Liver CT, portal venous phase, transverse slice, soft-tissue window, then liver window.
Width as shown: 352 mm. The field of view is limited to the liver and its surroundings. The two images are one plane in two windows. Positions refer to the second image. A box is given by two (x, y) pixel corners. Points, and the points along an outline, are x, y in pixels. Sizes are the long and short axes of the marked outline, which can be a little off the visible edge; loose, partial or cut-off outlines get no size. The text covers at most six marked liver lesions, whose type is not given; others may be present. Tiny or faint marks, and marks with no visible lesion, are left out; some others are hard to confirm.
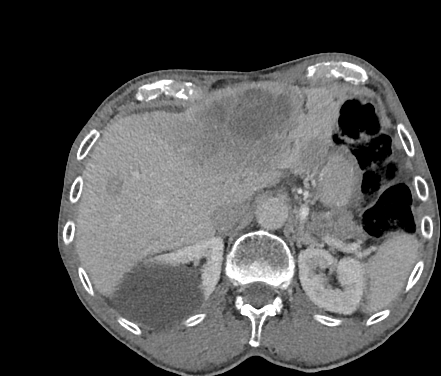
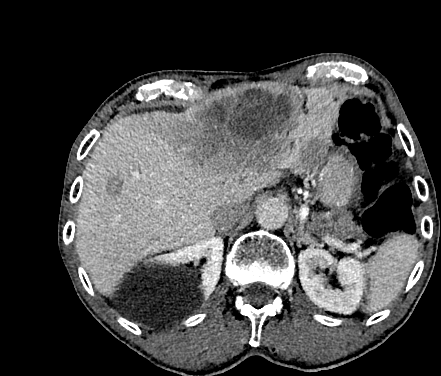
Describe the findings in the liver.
Three focal liver lesions are marked on this slice. (1) Large hypoattenuating, poorly enhancing lesion, mainly in the left lobe, at (238, 132). (2) 26 by 22 mm hypoattenuating lesion in the left hepatic lobe, within (300, 138)-(326, 169). (3) 18 by 14 mm hypoattenuating lesion in the right liver lobe, within (106, 175)-(123, 196).
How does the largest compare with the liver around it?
Lesion 1's attenuation is about 55 HU; the adjacent liver is about 85 HU.